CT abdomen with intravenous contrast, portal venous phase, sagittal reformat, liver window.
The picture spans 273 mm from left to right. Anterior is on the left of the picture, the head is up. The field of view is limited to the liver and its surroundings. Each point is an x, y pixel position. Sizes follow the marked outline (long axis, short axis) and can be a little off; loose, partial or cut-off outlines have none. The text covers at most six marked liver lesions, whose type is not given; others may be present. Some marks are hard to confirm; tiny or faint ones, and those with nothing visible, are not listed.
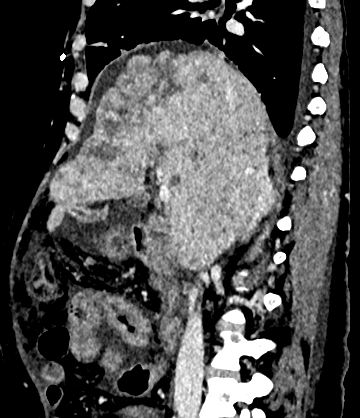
Findings: This plane shows at least five marked areas, which belong to at least four liver lesions. (1a) Large hypoattenuating part in the liver, at (148, 82). (1b) Hypoattenuating part in the liver, at (157, 151). (2) Hypoattenuating lesion, 8 mm, in the liver, at (175, 180). (3) 7 mm hypoattenuating lesion in the liver, at (202, 77). (4) 5 mm hypoattenuating lesion in the left lobe, at (60, 175). At this size, lesion 2 is too small to characterize. Part 1a is hypoattenuating to the liver parenchyma by about 25 HU (75 versus 100 HU). It enhances unevenly, from about 45 to 105 HU. It may consist of adjoining lesions.
Summary: Multiple liver lesions. All are hypoattenuating to the liver.